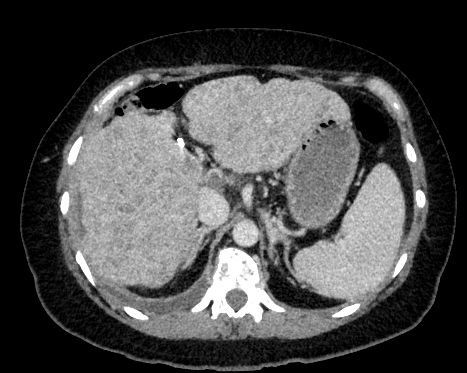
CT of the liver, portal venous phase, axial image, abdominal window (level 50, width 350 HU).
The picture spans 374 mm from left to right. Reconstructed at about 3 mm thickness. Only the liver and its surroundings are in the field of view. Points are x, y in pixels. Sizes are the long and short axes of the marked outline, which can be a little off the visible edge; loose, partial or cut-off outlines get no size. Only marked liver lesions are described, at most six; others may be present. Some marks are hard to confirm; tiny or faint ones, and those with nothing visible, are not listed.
On this image: This slice shows at least five marked areas, which belong to at least four liver lesions. (1a) Lobulated part with heterogeneous enhancement in the liver, at (171, 188). (1b) Hypoattenuating part, in the right lobe, at (162, 271). (2) Hypoattenuating lesion, in the liver, at (190, 168). (3) Hypoattenuating focal lesion, in the left hepatic lobe, at (210, 131). (4) Hypoattenuating focal lesion in the left lobe, at (271, 149). It is larger on the slices above. Part 1a may consist of adjoining lesions.
IMPRESSION: Multiple liver lesions in both lobes.